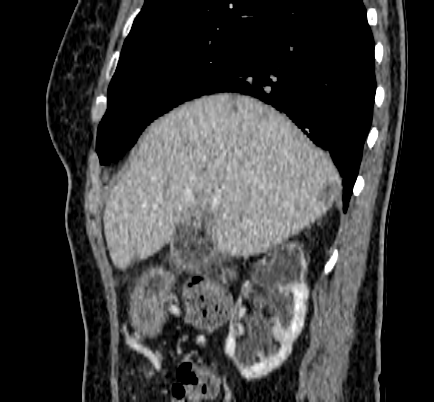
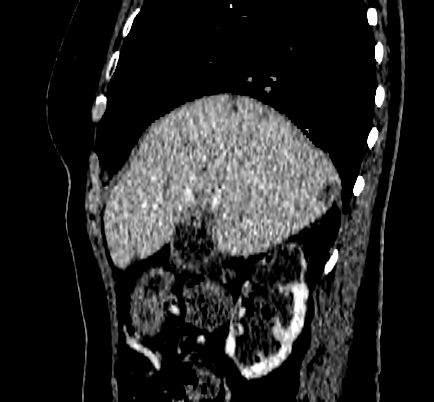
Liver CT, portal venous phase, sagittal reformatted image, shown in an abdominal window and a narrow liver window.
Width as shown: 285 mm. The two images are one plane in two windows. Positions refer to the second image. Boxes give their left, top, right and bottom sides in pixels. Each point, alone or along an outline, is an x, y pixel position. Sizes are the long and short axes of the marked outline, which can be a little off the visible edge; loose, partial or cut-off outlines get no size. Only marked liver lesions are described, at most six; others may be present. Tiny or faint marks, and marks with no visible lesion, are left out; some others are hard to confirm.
FINDINGS: Hypoattenuating, poorly enhancing focal lesion in the right hepatic lobe, toward the back, about 14 by 9 mm. Its attenuation is about 45 HU; the adjacent liver is about 105 HU. Position: left=320, top=183, right=336, bottom=203.
Impression: Hypoattenuating, poorly enhancing focal lesion in the right hepatic lobe, 1.4 cm on this plane.